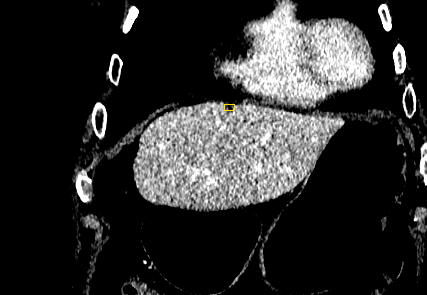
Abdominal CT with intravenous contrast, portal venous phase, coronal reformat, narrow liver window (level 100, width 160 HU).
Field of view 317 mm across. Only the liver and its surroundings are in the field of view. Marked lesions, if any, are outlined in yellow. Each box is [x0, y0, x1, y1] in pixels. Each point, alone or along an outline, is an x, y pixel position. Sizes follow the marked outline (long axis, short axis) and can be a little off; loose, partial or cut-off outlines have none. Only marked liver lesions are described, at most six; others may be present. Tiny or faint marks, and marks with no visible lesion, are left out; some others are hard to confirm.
Description: A hypoattenuating focal lesion is seen in the liver; it measures about 0.7 x 0.4 cm on this plane.
Conclusion: Hypoattenuating focal lesion, 7 mm, in the liver.